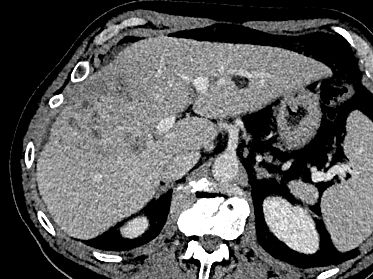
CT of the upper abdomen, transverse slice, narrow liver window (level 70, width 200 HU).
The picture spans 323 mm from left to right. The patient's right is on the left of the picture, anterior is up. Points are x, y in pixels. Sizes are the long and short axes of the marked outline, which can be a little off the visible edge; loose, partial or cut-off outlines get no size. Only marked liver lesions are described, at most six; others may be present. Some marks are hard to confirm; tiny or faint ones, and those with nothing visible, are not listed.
Description: This slice shows three marked liver lesions. (1) Large faintly hypoattenuating lesion, mainly in the right lobe, at (107, 84). (2) Oval hypoattenuating lesion, 16 x 12 mm, in the left liver lobe, at (241, 82). (3) Round hypoattenuating lesion, 14 x 12 mm, in the right hepatic lobe, at (136, 143). Lesion 1 is hypoattenuating to the liver parenchyma by about 15 HU (65 versus 80 HU). Its outline is notched, as when neighboring lesions touch.
Impression: Multiple liver lesions in both lobes. All are hypoattenuating to the liver.